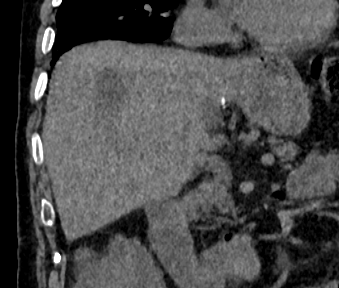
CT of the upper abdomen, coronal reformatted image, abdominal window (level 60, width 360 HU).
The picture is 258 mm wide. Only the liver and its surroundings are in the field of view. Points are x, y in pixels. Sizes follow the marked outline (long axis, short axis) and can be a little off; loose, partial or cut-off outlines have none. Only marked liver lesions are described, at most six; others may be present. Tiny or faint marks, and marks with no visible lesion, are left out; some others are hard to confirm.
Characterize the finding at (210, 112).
Lesion in the liver, about 20 x 12 mm.
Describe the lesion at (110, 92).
Lesion in the right hepatic lobe, about 39 x 25 mm.